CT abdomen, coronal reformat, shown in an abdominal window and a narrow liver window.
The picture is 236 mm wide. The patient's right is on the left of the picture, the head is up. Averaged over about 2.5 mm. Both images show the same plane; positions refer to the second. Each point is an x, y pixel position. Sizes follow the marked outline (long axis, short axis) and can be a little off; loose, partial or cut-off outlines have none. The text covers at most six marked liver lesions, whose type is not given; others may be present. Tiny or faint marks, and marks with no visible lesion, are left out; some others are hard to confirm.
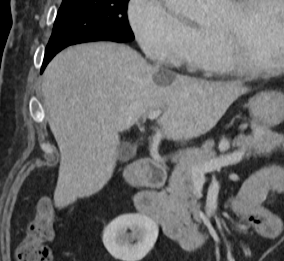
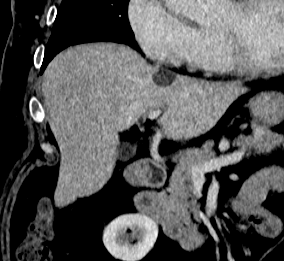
Oval hypoattenuating lesion in the liver, about 20 x 15 mm. It measures about 20 HU against about 85 HU in the liver around it. It is well circumscribed.